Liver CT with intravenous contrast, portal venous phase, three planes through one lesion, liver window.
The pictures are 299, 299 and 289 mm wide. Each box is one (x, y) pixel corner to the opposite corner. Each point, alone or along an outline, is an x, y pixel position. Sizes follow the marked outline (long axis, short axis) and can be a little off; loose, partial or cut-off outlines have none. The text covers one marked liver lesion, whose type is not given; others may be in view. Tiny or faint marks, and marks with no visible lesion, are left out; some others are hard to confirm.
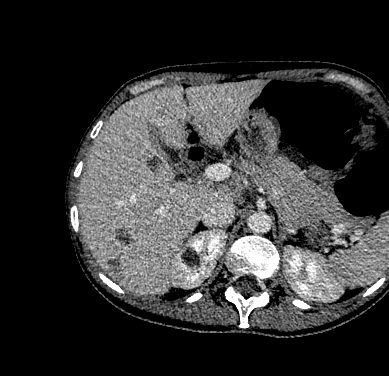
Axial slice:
Rounded hypoattenuating, poorly enhancing lesion in the right liver lobe, about 12 by 12 mm. It measures about 50 HU against about 100 HU in the liver around it. Its bounding box is (147, 156) to (161, 171).
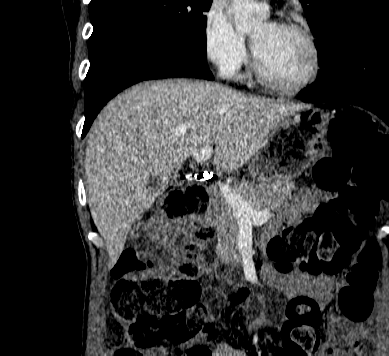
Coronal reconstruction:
13 by 12 mm. Position: (146, 176) to (161, 191).
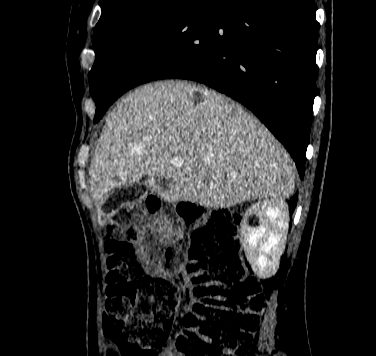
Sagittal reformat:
13 by 12 mm. Position: (156, 176) to (171, 191).
IMPRESSION: Rounded hypoattenuating, poorly enhancing lesion in the right liver lobe.